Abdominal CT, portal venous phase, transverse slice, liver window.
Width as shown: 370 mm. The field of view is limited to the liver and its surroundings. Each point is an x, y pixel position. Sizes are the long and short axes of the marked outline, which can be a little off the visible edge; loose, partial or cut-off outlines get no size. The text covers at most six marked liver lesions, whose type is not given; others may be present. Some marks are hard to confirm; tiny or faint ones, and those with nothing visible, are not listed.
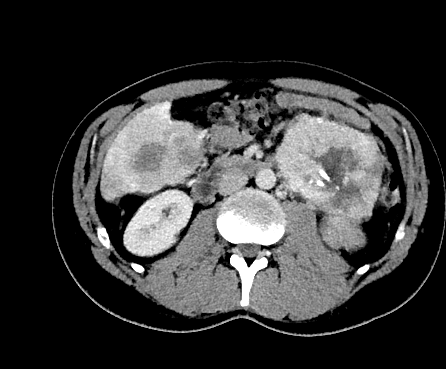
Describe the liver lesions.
This slice shows three marked areas, which belong to two liver lesions. (1a) Part, 36 x 26 mm, in the right lobe, at (148, 159). (1b) Part, in the liver, at (183, 152). (2) Focal lesion in the right lobe, at (109, 184). It is larger on the slices above.